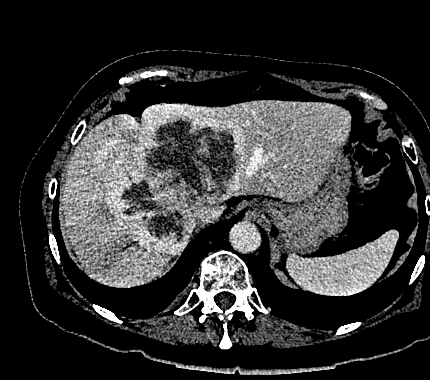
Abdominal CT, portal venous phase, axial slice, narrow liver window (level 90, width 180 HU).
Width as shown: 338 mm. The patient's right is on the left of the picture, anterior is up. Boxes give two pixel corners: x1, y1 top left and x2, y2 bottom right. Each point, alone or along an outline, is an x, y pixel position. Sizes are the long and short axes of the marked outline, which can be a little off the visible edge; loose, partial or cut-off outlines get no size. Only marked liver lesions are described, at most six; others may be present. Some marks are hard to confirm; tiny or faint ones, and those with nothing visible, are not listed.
Large hypoattenuating mass lesion in the liver. Its attenuation is about 65 HU; the adjacent liver is about 110 HU. It enhances only in part, measuring from about 15 to 140 HU. Position: (189, 154).